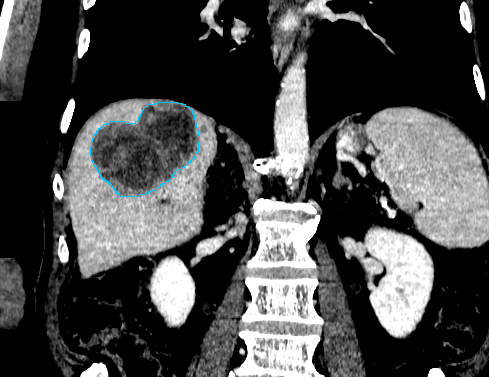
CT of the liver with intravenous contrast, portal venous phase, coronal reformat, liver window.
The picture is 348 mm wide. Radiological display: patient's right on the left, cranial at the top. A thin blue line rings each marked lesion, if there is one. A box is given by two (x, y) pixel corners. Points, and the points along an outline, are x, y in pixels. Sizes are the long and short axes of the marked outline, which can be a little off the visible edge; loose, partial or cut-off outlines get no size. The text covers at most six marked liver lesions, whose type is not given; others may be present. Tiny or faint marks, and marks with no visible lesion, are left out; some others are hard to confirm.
{"findings": "A hypoattenuating, poorly enhancing lesion is seen in the right lobe; it measures about 7.9 x 5.6 cm on this plane.", "appearance": "Its attenuation is about 45 HU; the adjacent liver is about 110 HU.", "impression": "Hypoattenuating, poorly enhancing lesion in the right lobe, 7.9 cm on this plane."}